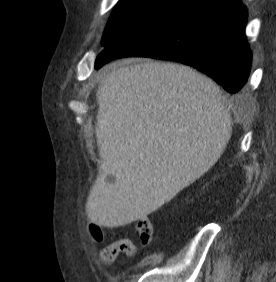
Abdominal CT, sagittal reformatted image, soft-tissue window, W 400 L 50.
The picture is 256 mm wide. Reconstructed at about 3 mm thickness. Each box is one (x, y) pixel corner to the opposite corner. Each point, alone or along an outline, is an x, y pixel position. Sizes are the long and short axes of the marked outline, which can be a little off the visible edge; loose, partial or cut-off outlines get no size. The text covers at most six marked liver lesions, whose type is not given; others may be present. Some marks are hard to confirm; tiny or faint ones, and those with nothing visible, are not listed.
FINDINGS: This plane shows a round hypoattenuating lesion in the right hepatic lobe, about 11 x 10 mm. Its attenuation is about 10 HU; the adjacent liver is about 75 HU. It is well defined. Its outline runs through 109,174 115,176 115,181 113,183 109,183 105,181 105,177.
Summary: Round hypoattenuating lesion in the right hepatic lobe, up to 1.1 cm here.